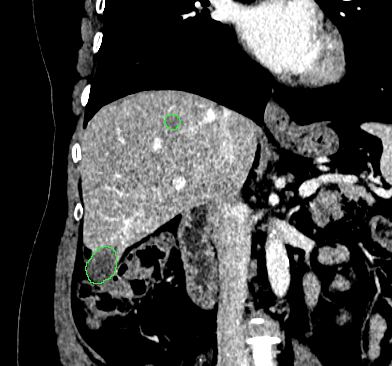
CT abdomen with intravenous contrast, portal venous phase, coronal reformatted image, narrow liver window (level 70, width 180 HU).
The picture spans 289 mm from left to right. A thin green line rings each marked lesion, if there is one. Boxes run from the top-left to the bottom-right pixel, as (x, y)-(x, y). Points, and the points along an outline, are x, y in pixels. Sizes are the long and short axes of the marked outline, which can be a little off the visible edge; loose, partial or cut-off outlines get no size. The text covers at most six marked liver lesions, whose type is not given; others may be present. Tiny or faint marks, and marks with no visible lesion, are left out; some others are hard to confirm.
Description: Two marked liver lesions are seen on this plane. (1) 28 x 20 mm ovoid hypoattenuating, poorly enhancing focal lesion in the right hepatic lobe, subcapsular, at (102, 265). (2) 11 x 10 mm rounded hypoattenuating lesion in the right lobe, at (172, 121). Lesion 1 measures about 40 HU against about 90 HU in the liver around it.
Summary: Multiple liver lesions in the right lobe, up to 2.8 cm here.